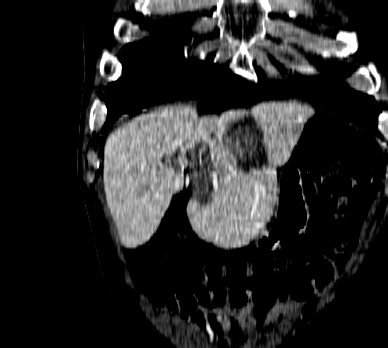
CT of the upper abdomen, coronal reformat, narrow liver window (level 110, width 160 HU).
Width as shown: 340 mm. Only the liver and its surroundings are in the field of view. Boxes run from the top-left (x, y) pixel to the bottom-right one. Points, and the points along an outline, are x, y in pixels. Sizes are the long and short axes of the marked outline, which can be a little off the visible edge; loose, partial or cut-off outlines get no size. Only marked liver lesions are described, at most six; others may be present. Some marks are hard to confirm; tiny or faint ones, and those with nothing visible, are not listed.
- Findings: This plane shows two marked areas that join into one lesion outside it. (1a) Lobulated hypoattenuating part, 56 by 43 mm overall, mainly in the left lobe, within (162, 143) to (215, 204). (1b) Hypoattenuating part, 53 by 37 mm, in the left liver lobe, within (224, 114) to (267, 173).
- Appearance: Part 1a is hypoattenuating to the liver parenchyma by about 50 HU (75 versus 125 HU). Its attenuation is heterogeneous, from about 55 to 120 HU. It may consist of adjoining lesions.